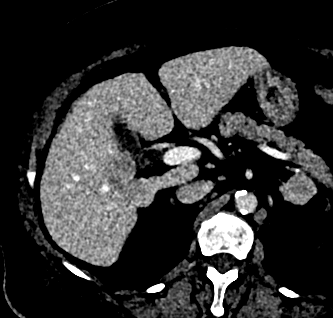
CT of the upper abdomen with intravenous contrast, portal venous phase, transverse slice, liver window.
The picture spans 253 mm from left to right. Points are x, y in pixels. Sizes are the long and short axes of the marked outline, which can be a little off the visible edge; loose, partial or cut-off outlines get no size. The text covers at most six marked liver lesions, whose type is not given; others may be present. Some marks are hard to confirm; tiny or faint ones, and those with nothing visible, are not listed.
Hypoattenuating mass in the right lobe, about 31 x 21 mm. It measures about 90 HU against about 110 HU in the liver around it. Location on the image: (122, 167).